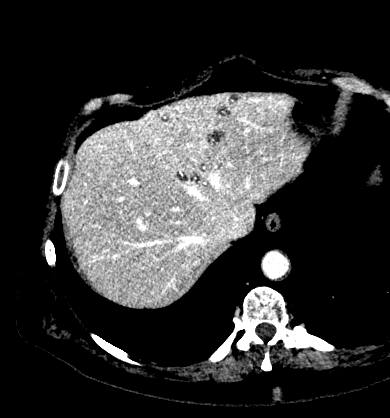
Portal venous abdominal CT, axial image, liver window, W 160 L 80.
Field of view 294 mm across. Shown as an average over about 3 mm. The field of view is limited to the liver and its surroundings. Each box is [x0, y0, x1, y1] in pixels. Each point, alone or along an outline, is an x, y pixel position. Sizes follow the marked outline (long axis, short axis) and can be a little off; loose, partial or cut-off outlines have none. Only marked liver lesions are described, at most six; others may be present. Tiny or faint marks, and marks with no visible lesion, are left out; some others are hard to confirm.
Description: Two focal liver lesions are marked on this slice. (1) Hypoattenuating lesion, 7 mm, in the left lobe, within [230, 94, 238, 101]. (2) Hypoattenuating lesion in the left liver lobe, at (217, 135). Lesion 1 is too small to characterize.
Impression: Two liver lesions in the left lobe on this slice.